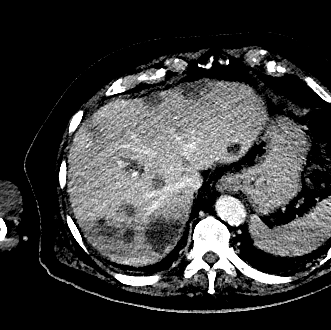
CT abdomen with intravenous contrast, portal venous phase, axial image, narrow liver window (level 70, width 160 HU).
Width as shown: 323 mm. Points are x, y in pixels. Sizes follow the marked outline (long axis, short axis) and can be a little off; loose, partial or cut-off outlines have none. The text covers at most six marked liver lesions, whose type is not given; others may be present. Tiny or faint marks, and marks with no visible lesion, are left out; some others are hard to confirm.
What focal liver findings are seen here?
There are seven marked areas on this slice; they are parts of six liver lesions. (1a) Large poorly enhancing, hypoattenuating part, mostly in the right hepatic lobe, at (162, 230). (2) Oval poorly enhancing, hypoattenuating mass lesion, in the left liver lobe, at (194, 90). This slice passes near its upper end. (3) Hypoattenuating lesion in the right lobe, at (94, 128). This slice passes near its upper end. (4) Poorly enhancing, hypoattenuating lesion, 18 by 14 mm, in the liver, at (153, 99). (1b) Poorly enhancing, hypoattenuating part, 16 by 13 mm, in the right liver lobe, toward the back, at (127, 210). (5) Round hypoattenuating, poorly enhancing lesion, 14 by 14 mm, in the right lobe, at (158, 182).
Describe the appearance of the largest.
Part 1a is hypoattenuating to the liver parenchyma by about 45 HU (35 versus 80 HU). Its outline is notched, as when neighboring lesions touch.